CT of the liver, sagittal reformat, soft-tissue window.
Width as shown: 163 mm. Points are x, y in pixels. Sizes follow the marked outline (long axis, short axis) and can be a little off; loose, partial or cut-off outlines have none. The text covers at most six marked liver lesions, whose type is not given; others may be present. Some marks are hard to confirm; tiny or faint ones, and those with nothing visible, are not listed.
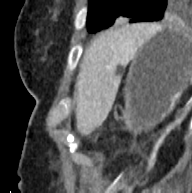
A hypoattenuating lesion is seen in the liver, subcapsular; it measures about 9 x 6 mm on this plane. Position: (119, 69).